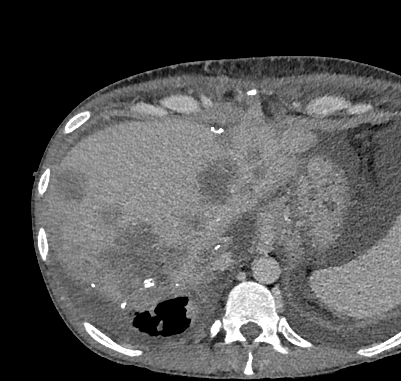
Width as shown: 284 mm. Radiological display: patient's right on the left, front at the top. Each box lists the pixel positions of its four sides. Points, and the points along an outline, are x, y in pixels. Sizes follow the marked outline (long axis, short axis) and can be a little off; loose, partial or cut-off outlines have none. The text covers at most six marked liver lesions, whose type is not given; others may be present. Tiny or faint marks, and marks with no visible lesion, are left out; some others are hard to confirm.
Portal venous abdominal CT, axial image, soft-tissue window, W 360 L 60.
Description: This slice shows six marked areas, which belong to three liver lesions. (1a) Hypoattenuating part, 86 by 52 mm overall, mainly in the right lobe, outline (109, 205) (121, 209) (123, 223) (147, 224) (169, 245) (186, 242) (193, 256) (209, 245) (214, 257) (200, 270) (189, 261) (171, 274) (167, 285) (147, 282) (131, 293) (122, 293) (97, 261) (98, 253) (114, 236) (100, 216). (1b) 42 by 39 mm hypoattenuating, poorly enhancing part in the liver, outline (222, 155) (230, 157) (236, 163) (240, 171) (240, 181) (243, 183) (252, 184) (252, 194) (242, 194) (235, 190) (231, 198) (225, 204) (210, 208) (202, 208) (196, 193) (197, 173) (208, 161). (2) Poorly enhancing, hypoattenuating lesion, 27 by 23 mm, in the right lobe, outline (65, 169) (77, 170) (86, 179) (85, 195) (83, 199) (75, 205) (70, 205) (64, 202) (59, 197) (54, 188) (53, 183) (56, 173). (1c) Hypoattenuating part in the liver, at (193, 224). (1d) 23 by 12 mm ovoid hypoattenuating part in the left hepatic lobe, outline (251, 149) (259, 150) (265, 163) (265, 175) (259, 180) (255, 180) (253, 178) (250, 167) (246, 160) (246, 155). (3) Hypoattenuating, poorly enhancing focal lesion, in the left lobe, at (225, 141). Part 1a measures about 40 HU against about 75 HU in the liver around it. Its outline is notched, as when neighboring lesions touch. It contains markedly hyperattenuating material (over 300 HU) at (146, 281).
Conclusion: Multiple liver lesions in both lobes, up to 8.6 cm here. All are hypoattenuating to the liver.